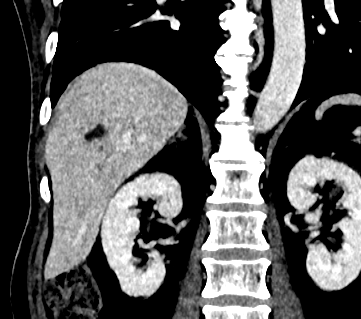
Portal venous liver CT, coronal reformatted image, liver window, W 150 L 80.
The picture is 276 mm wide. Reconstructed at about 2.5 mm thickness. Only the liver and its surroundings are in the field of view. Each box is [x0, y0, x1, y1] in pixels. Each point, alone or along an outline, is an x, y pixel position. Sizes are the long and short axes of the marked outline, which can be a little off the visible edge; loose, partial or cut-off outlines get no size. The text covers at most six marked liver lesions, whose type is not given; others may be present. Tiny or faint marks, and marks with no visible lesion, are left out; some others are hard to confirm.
Ovoid hypoattenuating focal lesion in the right lobe, about 1.7 x 1.1 cm. It is hypoattenuating to the liver parenchyma by about 85 HU (15 versus 100 HU). It is well defined. Outline: 98,124 102,125 106,131 106,134 102,137 95,137 92,140 87,140 85,137 86,133.